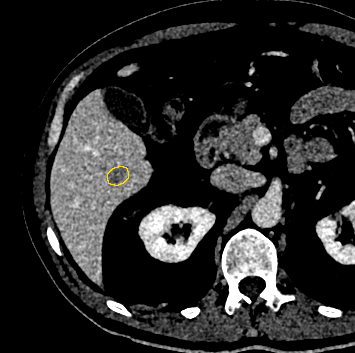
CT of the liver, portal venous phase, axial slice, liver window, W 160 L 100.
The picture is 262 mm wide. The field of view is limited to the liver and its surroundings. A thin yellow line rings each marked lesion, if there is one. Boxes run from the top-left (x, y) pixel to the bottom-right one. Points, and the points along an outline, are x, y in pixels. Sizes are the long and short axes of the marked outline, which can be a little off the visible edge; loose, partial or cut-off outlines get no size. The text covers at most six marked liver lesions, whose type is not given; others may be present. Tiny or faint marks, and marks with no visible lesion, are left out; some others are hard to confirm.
{"findings": "There is a hypoattenuating lesion in the right liver lobe, measuring about 16 x 12 mm.", "appearance": "It measures about 75 HU against about 105 HU in the liver around it.", "impression": "Hypoattenuating lesion in the right liver lobe, 1.6 cm on this slice."}